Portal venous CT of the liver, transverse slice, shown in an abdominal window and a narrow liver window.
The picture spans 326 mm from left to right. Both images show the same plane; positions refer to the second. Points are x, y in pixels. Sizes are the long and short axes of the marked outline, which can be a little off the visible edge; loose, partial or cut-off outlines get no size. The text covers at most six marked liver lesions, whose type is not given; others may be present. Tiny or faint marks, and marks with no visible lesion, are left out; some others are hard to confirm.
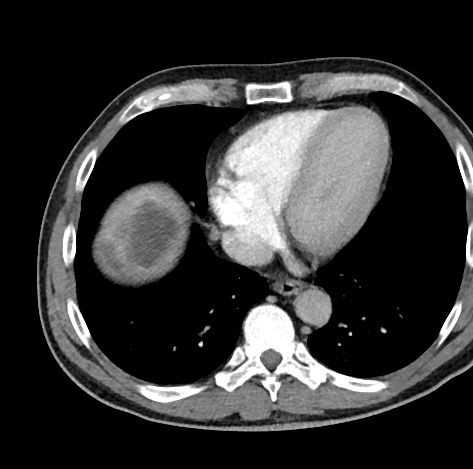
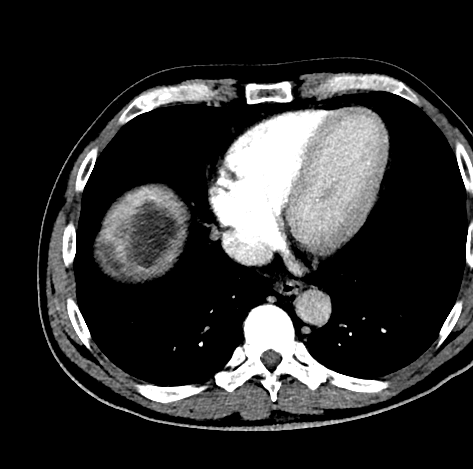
Description: One marked liver lesion appears as two separate parts on this slice. (1a) Rounded hypoattenuating part in the right hepatic lobe, at (149, 233). This slice passes near its upper end. (1b) Hypoattenuating part in the right lobe, at (105, 249). It is larger on the slices below. Part 1a is hypoattenuating to the liver parenchyma by about 60 HU (15 versus 75 HU). It is heterogeneous, ranging from about 0 to 50 HU.